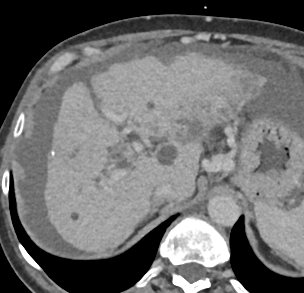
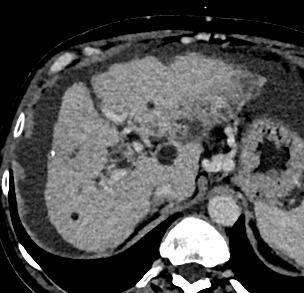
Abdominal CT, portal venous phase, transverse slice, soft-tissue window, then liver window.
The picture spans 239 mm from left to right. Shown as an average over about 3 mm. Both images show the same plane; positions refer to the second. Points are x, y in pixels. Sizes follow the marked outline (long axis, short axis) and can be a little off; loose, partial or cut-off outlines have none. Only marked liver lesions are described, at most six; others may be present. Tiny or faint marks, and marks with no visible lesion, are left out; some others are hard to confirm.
There are at least five marked areas on this slice; they are parts of at least four liver lesions. (1a) Hypoattenuating, poorly enhancing part in the left liver lobe, at (191, 128). (1b) 1.7 x 1.5 cm round hypoattenuating part in the liver, at (166, 155). (2) Hypoattenuating lesion, in the left lobe, at (165, 58). (3) Hypoattenuating lesion, 0.6 cm, in the liver, at (150, 105). (4) 0.6 cm hypoattenuating lesion in the right hepatic lobe, posteriorly, at (74, 216). At this size, lesions 3 and 4 are too small to characterize. Part 1a's attenuation is about 50 HU; the adjacent liver is about 85 HU.